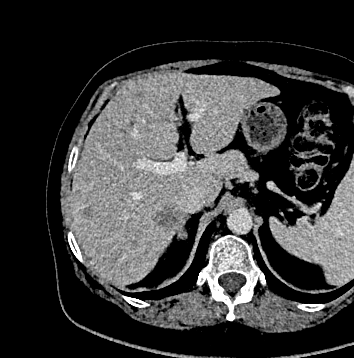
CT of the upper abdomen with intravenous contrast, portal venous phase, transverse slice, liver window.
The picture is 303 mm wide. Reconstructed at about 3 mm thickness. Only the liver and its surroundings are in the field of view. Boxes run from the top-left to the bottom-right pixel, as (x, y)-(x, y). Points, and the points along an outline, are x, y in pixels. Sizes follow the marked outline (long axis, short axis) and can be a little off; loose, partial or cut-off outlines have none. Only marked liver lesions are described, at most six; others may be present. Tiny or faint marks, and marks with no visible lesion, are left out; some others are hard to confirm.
FINDINGS: This slice shows at least two marked liver lesions. (1) Round hypoattenuating focal lesion, 2.4 x 2.2 cm, in the right lobe, outline (164, 205) (173, 206) (179, 213) (179, 221) (170, 229) (161, 227) (153, 220) (154, 214). (2) 0.9 cm hypoattenuating lesion in the right hepatic lobe, outline (88, 207) (91, 208) (92, 211) (91, 214) (87, 217) (83, 214) (83, 210). Lesion 2 is too small to characterize. Lesion 1 measures about 50 HU against about 80 HU in the liver around it.
Conclusion: Multiple liver lesions in the right lobe, up to 2.4 cm here.